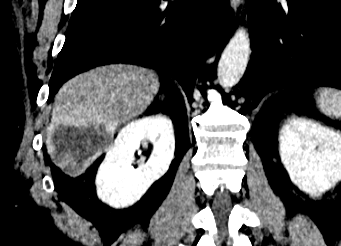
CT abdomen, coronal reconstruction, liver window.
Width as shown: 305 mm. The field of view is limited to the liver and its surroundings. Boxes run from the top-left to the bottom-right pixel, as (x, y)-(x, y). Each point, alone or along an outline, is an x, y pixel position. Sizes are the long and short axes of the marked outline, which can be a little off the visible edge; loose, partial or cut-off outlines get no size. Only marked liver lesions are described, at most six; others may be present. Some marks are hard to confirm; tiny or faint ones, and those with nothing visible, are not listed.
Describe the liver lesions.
This plane shows a hypoattenuating mass in the right hepatic lobe, subcapsular, about 56 by 46 mm.
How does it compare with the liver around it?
It is hypoattenuating to the liver parenchyma by about 50 HU (25 versus 75 HU).
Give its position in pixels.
Position: (51, 123)-(111, 173).